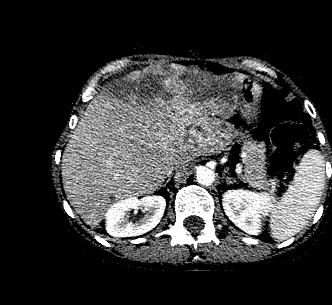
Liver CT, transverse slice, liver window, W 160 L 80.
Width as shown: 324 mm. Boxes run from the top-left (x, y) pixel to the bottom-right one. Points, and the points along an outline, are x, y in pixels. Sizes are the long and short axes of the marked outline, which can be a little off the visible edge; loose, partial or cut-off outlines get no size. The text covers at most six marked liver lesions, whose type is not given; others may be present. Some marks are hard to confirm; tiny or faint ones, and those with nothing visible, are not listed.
On this image: This slice shows five marked areas, which belong to two liver lesions. (1a) 63 x 34 mm hypoattenuating part in the liver, outline 146,71 164,75 164,80 163,81 164,85 171,95 168,99 165,100 159,98 149,104 141,105 135,102 124,101 112,95 107,89 108,85 114,80 122,79 128,77 132,74 142,73. (1b) Lobulated hypoattenuating part in the left lobe, at (200, 90). (2a) Part, in the liver, at (213, 143). (1c) Hypoattenuating part, in the left hepatic lobe, at (166, 69). (2b) Hypoattenuating part, in the liver, at (203, 134). Part 1a's attenuation is about 55 HU; the adjacent liver is about 85 HU.
Impression: Multiple liver lesions.